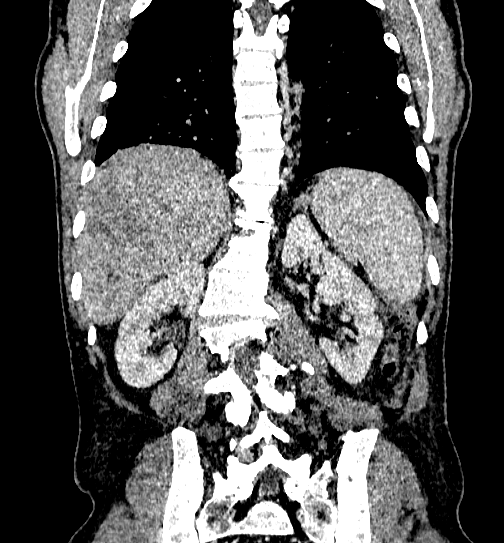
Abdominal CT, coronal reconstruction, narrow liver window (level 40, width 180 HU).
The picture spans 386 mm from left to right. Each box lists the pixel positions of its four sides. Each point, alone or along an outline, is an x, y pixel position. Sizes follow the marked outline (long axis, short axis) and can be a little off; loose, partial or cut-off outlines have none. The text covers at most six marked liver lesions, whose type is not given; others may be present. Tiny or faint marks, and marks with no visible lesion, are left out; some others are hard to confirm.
- Findings: Two focal liver lesions are marked on this plane. (1) Mildly hypoattenuating lesion, in the right lobe, at (113, 217). (2) 1.0 x 0.9 cm rounded hypoattenuating lesion in the right liver lobe, outline (109, 272) (112, 272) (117, 277) (116, 281) (106, 281) (106, 274).
- Appearance: Lesion 1 is hypoattenuating to the liver parenchyma by about 15 HU (45 versus 60 HU).
- Impression: Multiple liver lesions in the right lobe.